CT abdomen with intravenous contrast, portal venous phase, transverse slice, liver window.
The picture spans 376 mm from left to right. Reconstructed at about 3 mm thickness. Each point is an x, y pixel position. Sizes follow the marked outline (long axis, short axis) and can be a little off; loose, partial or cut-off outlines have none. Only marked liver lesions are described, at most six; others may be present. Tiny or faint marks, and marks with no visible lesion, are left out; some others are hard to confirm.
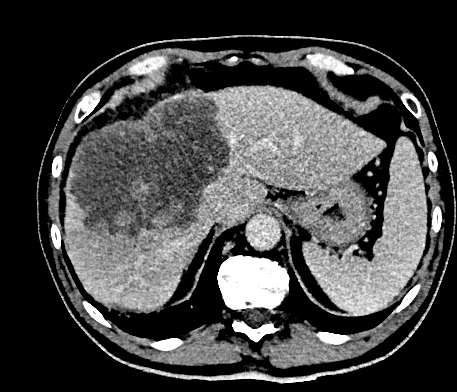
On this image: This slice shows a hypoattenuating lesion mainly in the right lobe, about 148 by 111 mm. It is hypoattenuating to the liver parenchyma by about 50 HU (30 versus 80 HU).
Impression: Hypoattenuating lesion, 14.8 cm, mainly in the right lobe.